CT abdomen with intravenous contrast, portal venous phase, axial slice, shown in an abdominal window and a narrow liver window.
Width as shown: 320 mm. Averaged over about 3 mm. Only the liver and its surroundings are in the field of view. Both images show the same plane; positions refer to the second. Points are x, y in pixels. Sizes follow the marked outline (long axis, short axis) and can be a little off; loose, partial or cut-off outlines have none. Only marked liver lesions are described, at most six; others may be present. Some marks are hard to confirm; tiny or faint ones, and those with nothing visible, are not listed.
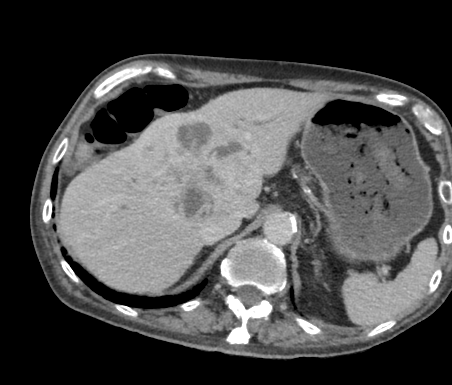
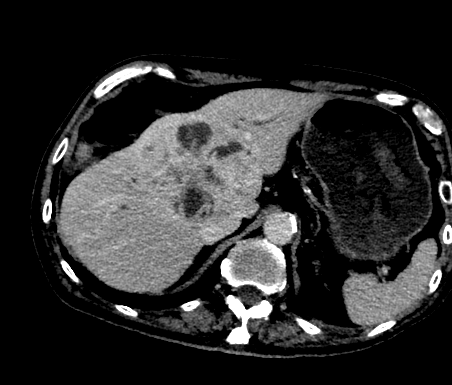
Large hypoattenuating lesion in the liver. Its attenuation is about 85 HU; the adjacent liver is about 110 HU. It enhances only in part, measuring from about 25 to 120 HU. It may consist of adjoining lesions. Location on the image: (202, 162).